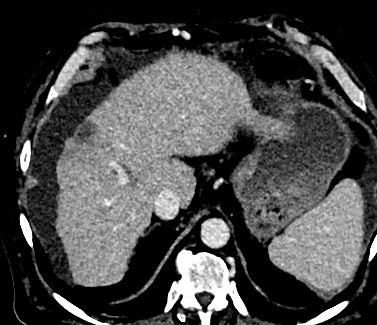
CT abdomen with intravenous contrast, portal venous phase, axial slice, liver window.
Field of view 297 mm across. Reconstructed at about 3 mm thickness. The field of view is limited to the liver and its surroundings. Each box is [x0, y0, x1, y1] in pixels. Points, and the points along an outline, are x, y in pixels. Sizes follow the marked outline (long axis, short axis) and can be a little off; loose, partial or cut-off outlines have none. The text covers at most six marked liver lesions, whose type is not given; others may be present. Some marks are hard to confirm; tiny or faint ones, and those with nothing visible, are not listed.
FINDINGS: An ovoid poorly enhancing, hypoattenuating focal lesion is seen in the right lobe; it measures about 1.9 x 1.4 cm on this slice. It is hypoattenuating to the liver parenchyma by about 45 HU (45 versus 90 HU). Its bounding box is [75, 121, 95, 142].
Conclusion: Ovoid poorly enhancing, hypoattenuating focal lesion in the right lobe, 1.9 cm on this slice.